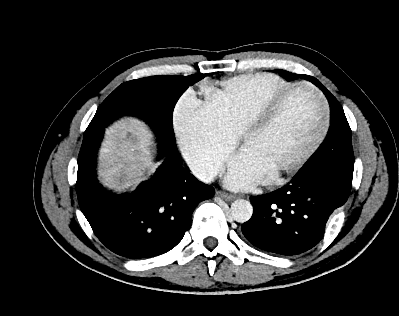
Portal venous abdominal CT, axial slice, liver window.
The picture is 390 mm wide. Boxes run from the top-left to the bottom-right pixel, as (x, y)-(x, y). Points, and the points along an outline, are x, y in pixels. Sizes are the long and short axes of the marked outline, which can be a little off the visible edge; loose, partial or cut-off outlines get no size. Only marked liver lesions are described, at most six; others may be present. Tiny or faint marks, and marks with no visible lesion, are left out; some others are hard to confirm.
Description: This slice shows a mass mainly in the right lobe. This slice passes near its upper end. Position: (127, 148).
IMPRESSION: Mass mainly in the right lobe.